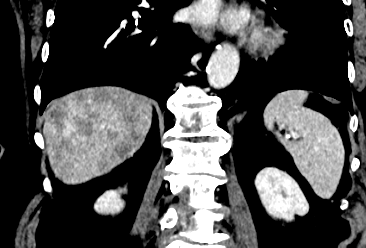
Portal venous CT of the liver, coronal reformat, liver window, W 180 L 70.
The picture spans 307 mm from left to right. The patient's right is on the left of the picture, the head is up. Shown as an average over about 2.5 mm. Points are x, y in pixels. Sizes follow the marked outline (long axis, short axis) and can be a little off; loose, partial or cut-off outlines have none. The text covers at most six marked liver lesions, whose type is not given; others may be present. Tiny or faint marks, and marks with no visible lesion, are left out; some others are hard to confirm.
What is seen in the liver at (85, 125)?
Hypoattenuating mass in the right lobe. Its attenuation is about 75 HU; the adjacent liver is about 100 HU. It may consist of adjoining lesions.
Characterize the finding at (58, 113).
Hypoattenuating lesion in the right lobe, about 21 x 16 mm. It is hypoattenuating to the liver parenchyma by about 30 HU (70 versus 100 HU).
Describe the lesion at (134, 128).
Faintly hypoattenuating mass in the right hepatic lobe, abutting the liver capsule. It measures about 75 HU against about 90 HU in the liver around it. It may consist of adjoining lesions.